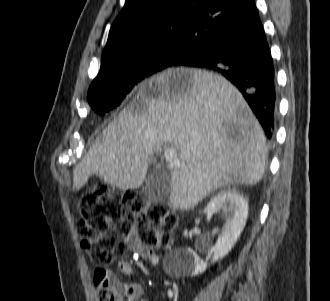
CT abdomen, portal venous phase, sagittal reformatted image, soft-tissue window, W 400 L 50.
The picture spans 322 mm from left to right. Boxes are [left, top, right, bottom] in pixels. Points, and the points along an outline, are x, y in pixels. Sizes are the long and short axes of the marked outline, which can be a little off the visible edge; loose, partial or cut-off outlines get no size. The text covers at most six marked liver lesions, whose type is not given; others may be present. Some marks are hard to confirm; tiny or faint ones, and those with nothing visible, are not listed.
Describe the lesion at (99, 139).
Hypoattenuating focal lesion in the liver. This plane passes near its edge.
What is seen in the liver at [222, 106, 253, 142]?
Hypoattenuating, poorly enhancing lesion in the right hepatic lobe, toward the back, subcapsular, about 4.0 x 2.4 cm overall. It measures about 45 HU against about 80 HU in the liver around it. It could be a cluster of lesions or two adjacent lesions that have merged.
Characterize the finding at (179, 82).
Lobulated hypoattenuating lesion mainly in the right lobe, subcapsular, about 7.2 x 2.9 cm overall. It measures about 25 HU against about 85 HU in the liver around it. Its outline is notched, as when neighboring lesions touch.